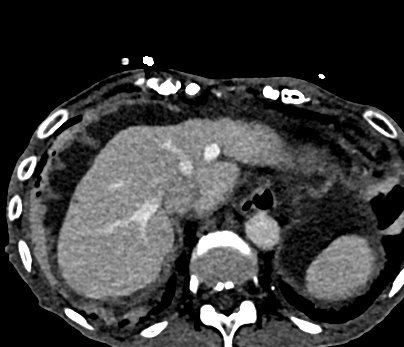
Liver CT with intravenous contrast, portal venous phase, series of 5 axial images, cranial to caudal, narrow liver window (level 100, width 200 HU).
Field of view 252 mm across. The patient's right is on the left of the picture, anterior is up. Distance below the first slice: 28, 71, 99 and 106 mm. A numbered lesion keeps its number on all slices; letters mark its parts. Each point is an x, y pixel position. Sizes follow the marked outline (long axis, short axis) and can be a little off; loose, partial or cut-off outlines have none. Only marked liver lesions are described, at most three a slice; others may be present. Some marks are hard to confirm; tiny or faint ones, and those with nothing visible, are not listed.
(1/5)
No marked lesion here.
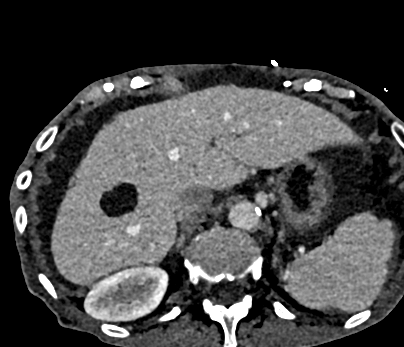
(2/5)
(1) This slice shows a hypoattenuating focal lesion in the right liver lobe, about 23 x 18 mm. Its attenuation is about 15 HU; the adjacent liver is about 110 HU. It is well circumscribed.
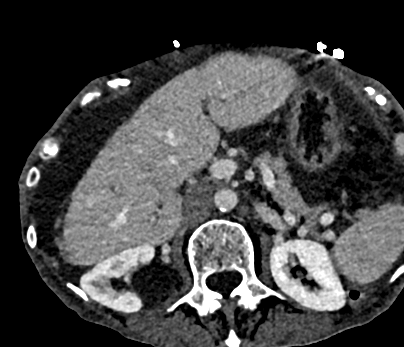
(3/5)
No liver lesion is outlined on this slice.
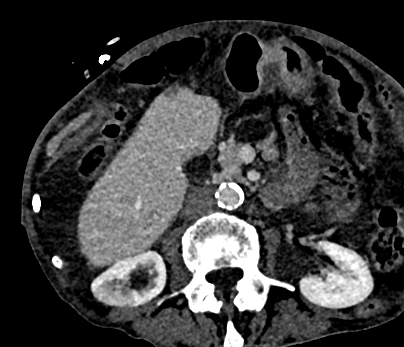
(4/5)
(2) There is a hypoattenuating lesion in the liver, measuring about 8 x 4 mm. It is too small to characterize. Location on the image: (170, 92).
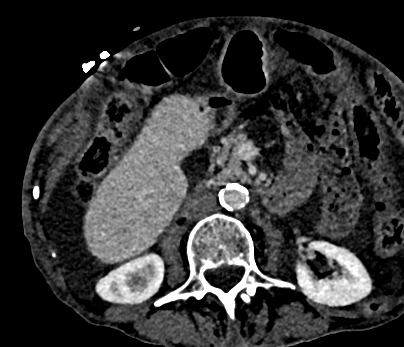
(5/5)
(3) This slice shows a hypoattenuating lesion in the left hepatic lobe, about 5 mm. At this size it is too small to characterize. It lies at (201, 108).
Impression: Three liver lesions are marked in the scan in both lobes. The largest spans 22 mm transverse, 21 mm anteroposterior and 21 mm craniocaudal, volume about 4.6 mL.